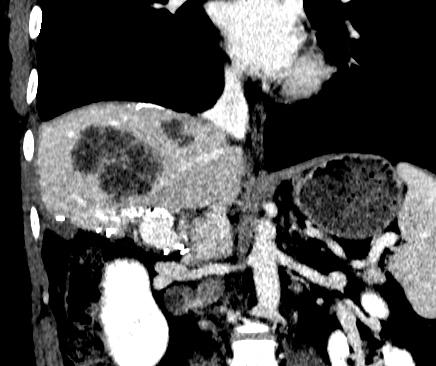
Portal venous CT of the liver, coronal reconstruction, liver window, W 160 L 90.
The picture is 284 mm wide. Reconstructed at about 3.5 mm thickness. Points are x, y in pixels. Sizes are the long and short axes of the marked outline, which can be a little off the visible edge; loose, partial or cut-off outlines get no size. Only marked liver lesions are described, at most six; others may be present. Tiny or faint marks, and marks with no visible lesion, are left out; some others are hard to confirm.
{"findings": "This plane shows two marked liver lesions. (1) Poorly enhancing, hypoattenuating mass lesion, 6.0 x 4.7 cm, in the right hepatic lobe, at (126, 168). (2) 2.3 x 1.4 cm oval poorly enhancing, hypoattenuating lesion mostly in the right hepatic lobe, at (175, 129).", "appearance": "Lesion 1 is hypoattenuating to the liver parenchyma by about 70 HU (50 versus 120 HU). It is well defined.", "impression": "Multiple liver lesions in the right lobe, up to 6.0 cm here."}